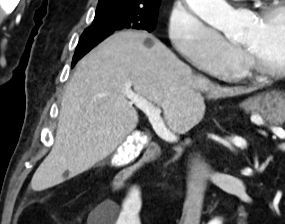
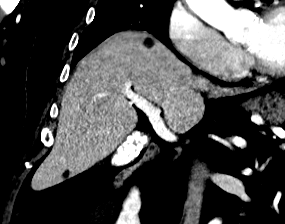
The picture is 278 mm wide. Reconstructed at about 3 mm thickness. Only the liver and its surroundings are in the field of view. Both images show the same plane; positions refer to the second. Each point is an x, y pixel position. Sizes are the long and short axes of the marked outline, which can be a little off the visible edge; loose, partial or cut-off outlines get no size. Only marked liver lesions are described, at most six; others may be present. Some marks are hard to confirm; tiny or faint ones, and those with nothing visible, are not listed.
Liver CT, coronal reformat, soft-tissue window, then liver window.
Two marked liver lesions are seen on this plane. (1) Hypoattenuating focal lesion, 12 by 11 mm, in the right hepatic lobe, at (148, 42). (2) Hypoattenuating focal lesion, 9 by 7 mm, in the right liver lobe, at (66, 173). Lesion 1 is hypoattenuating to the liver parenchyma by about 95 HU (15 versus 110 HU). It is well defined.